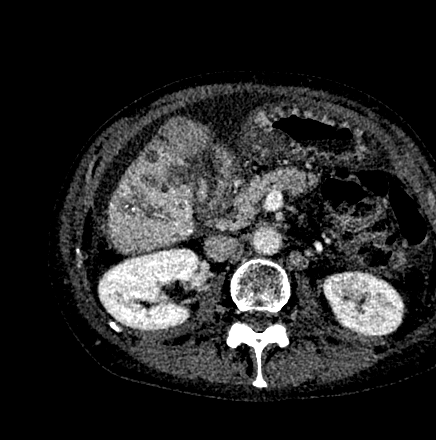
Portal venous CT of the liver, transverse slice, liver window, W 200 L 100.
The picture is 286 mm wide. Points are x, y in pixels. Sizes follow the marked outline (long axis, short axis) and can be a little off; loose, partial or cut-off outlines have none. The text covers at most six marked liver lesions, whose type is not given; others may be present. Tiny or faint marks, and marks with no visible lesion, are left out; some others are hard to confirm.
{"findings": "One marked liver lesion appears as at least two separate parts on this slice. (1a) Lobulated hypoattenuating part, in the liver, at (185, 172). It is larger on the slices above. (1b) Hypoattenuating part in the liver, at (152, 155). It is larger on the slices above.", "appearance": "Part 1a is hypoattenuating to the liver parenchyma by about 45 HU (65 versus 110 HU). It shows heterogeneous contrast enhancement, from about 40 to 100 HU. It could be a cluster of lesions or two adjacent lesions that have merged."}